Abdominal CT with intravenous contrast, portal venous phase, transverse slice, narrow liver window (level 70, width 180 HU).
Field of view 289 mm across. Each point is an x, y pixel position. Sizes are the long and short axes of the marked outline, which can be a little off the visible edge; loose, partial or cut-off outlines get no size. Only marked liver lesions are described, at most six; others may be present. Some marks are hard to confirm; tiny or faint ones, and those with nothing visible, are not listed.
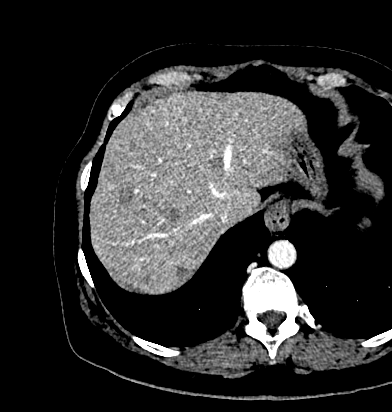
Four marked liver lesions are seen on this slice. (1) 14 x 13 mm rounded hypoattenuating focal lesion in the right lobe, at (125, 196). (2) 11 x 10 mm hypoattenuating, poorly enhancing lesion in the right liver lobe, at (172, 214). (3) 11 x 9 mm round hypoattenuating lesion in the liver, at (217, 163). (4) Hypoattenuating lesion in the right liver lobe, toward the back, at (181, 271). Lesion 1's attenuation is about 65 HU; the adjacent liver is about 85 HU.